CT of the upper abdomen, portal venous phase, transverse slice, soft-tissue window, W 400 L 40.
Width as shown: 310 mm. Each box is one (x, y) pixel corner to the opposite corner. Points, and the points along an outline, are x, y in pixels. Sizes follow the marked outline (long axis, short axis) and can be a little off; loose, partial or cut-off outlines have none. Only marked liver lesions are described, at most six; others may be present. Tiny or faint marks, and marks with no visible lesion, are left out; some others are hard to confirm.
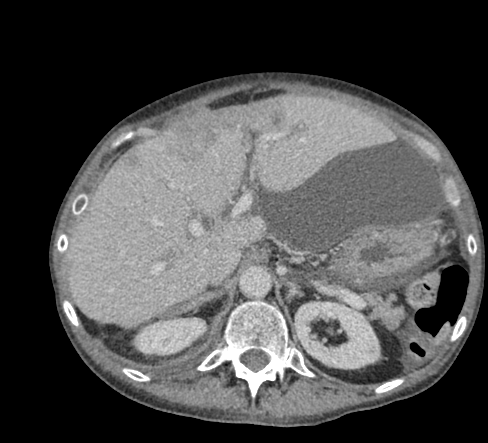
On this image: Two marked liver lesions are seen on this slice. (1) Large hypoattenuating lesion, mainly in the left lobe, at (192, 132). (2) Hypoattenuating lesion, in the liver, at (133, 160). This slice passes near its upper end. Lesion 1 is hypoattenuating to the liver parenchyma by about 25 HU (80 versus 105 HU). It could be a cluster of lesions or two adjacent lesions that have merged.
IMPRESSION: Multiple liver lesions.